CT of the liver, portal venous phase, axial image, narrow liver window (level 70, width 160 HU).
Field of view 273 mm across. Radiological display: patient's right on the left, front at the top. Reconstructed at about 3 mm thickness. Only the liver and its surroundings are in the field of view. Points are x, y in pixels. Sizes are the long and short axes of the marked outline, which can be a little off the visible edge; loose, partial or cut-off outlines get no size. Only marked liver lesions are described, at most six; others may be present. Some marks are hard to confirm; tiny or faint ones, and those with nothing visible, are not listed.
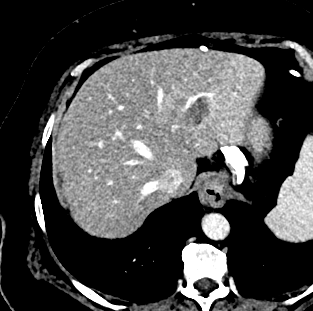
Description: Hypoattenuating lesion in the left liver lobe. It lies at (193, 112).
Impression: Hypoattenuating lesion in the left liver lobe.